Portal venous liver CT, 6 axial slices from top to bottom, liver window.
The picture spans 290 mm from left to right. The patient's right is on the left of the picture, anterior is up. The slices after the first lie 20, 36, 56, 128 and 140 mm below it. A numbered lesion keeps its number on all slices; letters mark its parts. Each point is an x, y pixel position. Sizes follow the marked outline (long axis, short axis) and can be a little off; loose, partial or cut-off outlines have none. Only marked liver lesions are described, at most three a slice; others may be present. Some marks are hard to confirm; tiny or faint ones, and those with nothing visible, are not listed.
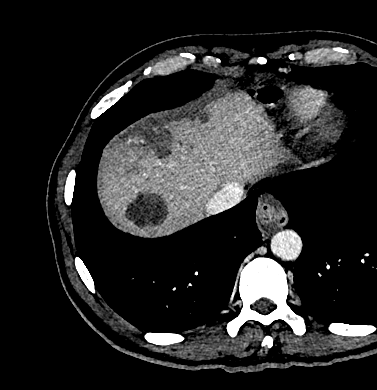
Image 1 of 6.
There are four marked areas on this slice; they are parts of three liver lesions. (1a) Hypoattenuating part mostly in the right hepatic lobe, subcapsular, at (152, 136). (2) 33 x 26 mm hypoattenuating mass in the right hepatic lobe, at (148, 209). (1b) Hypoattenuating part in the right hepatic lobe, at (131, 169). Part 1a's attenuation is about 65 HU; the adjacent liver is about 105 HU.
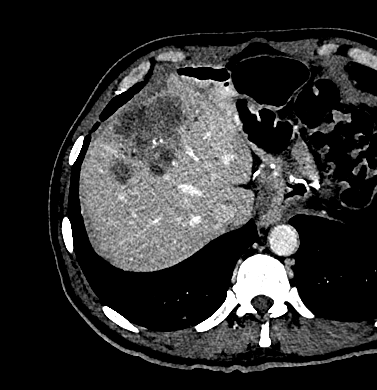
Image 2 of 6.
One marked liver lesion appears as two separate parts on this slice. (1a) 62 x 53 mm hypoattenuating part mainly in the right lobe, at (148, 131). (1b) Round hypoattenuating part, 19 x 18 mm, in the right liver lobe, at (122, 170). Part 1a is hypoattenuating to the liver parenchyma by about 50 HU (65 versus 115 HU).
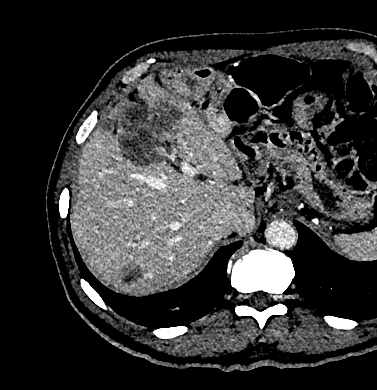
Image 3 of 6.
Two focal liver lesions are marked on this slice. (1) Poorly enhancing, hypoattenuating lesion, 64 x 50 mm, mostly in the right hepatic lobe, at (144, 131). (3) Rounded hypoattenuating, poorly enhancing lesion, 17 x 15 mm, in the right hepatic lobe, posteriorly, at (130, 274). Lesion 1 is hypoattenuating to the liver parenchyma by about 50 HU (60 versus 110 HU).
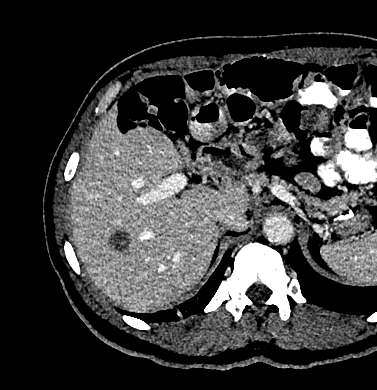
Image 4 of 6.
(4) This slice shows a round poorly enhancing, hypoattenuating lesion in the right liver lobe, about 17 x 17 mm. Its attenuation is about 50 HU; the adjacent liver is about 115 HU. It is well defined.
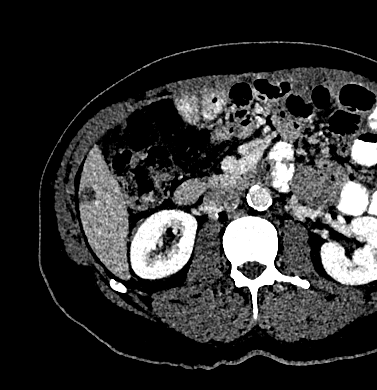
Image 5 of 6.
(5) A poorly enhancing, hypoattenuating lesion is seen in the right liver lobe, subcapsular; it measures about 13 x 13 mm on this slice. It measures about 50 HU against about 115 HU in the liver around it. It is well circumscribed. It lies at (87, 194).
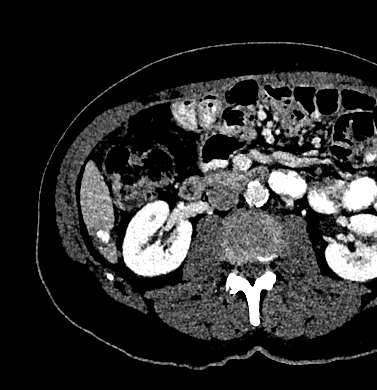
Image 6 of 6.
(6) A rounded hyperattenuating focal lesion is seen in the right hepatic lobe, subcapsular; it measures about 15 x 14 mm on this slice. It is hyperattenuating to the liver parenchyma by about 40 HU (150 versus 110 HU).
Conclusion: The scan holds seven marked liver lesions.